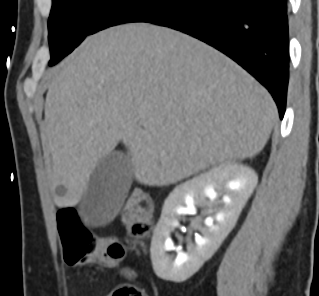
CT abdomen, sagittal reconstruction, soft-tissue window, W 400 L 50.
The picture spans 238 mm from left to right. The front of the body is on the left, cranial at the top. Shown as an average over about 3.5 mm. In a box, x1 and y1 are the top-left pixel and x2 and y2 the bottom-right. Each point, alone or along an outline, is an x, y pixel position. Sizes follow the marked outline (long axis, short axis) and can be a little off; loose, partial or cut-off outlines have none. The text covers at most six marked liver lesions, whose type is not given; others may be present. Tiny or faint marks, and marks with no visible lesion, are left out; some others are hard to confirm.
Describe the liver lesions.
This plane shows a hypoattenuating focal lesion in the liver, about 10 x 10 mm.
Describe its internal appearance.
Its attenuation is about 15 HU; the adjacent liver is about 70 HU. It is well defined.
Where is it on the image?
Location on the image: x1=55 y1=185 x2=66 y2=196.